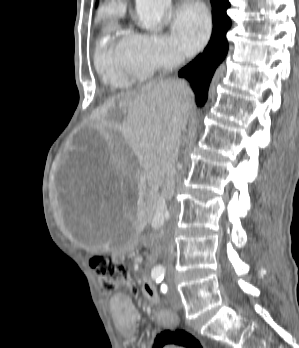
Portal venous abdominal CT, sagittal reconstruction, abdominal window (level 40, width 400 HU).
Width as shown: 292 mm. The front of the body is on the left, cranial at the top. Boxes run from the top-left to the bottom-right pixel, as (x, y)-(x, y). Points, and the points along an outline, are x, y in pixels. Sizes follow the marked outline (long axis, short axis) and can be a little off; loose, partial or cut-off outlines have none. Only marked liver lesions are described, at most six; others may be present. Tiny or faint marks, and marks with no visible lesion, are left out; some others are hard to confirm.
{"findings": "Two marked liver lesions are seen on this plane. (1) 12.6 x 9.0 cm poorly enhancing, hypoattenuating mass lesion in the left lobe, outline (90, 123) (119, 131) (141, 168) (137, 180) (136, 230) (130, 239) (125, 239) (115, 249) (107, 245) (82, 245) (75, 241) (63, 221) (58, 220) (53, 196) (52, 172) (60, 165) (65, 141) (72, 140) (80, 125). (2) 3.0 x 2.1 cm hypoattenuating, poorly enhancing lesion in the left hepatic lobe, outline (118, 96) (124, 96) (127, 100) (127, 116) (125, 120) (123, 120) (120, 124) (111, 124) (110, 122) (107, 122) (105, 120) (105, 115) (109, 106) (112, 105) (115, 98) (117, 98).", "appearance": "Lesion 1's attenuation is about 40 HU; the adjacent liver is about 95 HU.", "impression": "Two liver lesions in the left lobe, the largest 12.6 cm on this plane."}